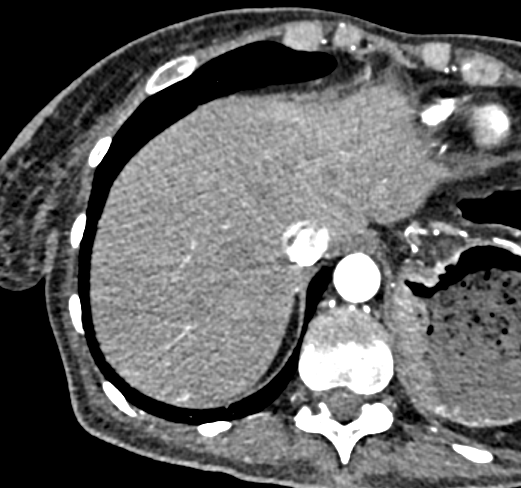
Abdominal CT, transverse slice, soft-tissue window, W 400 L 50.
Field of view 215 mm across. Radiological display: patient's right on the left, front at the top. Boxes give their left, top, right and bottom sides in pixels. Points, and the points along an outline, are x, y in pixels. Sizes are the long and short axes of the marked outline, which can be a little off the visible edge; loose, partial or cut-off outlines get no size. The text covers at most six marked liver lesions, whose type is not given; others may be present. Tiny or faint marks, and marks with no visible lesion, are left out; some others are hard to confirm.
Findings: Hyperattenuating lesion in the right liver lobe, posteriorly, subcapsular, about 6 by 4 mm. At this size it is too small to characterize. Outline: (181, 390) (186, 390) (188, 396) (179, 401) (176, 399) (176, 394).
Summary: Hyperattenuating lesion in the right liver lobe, 6 mm on this slice.